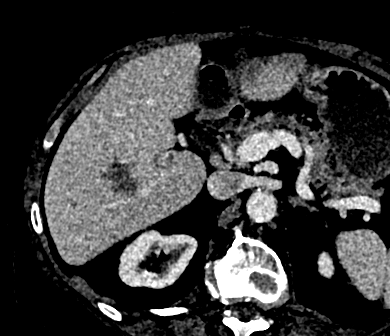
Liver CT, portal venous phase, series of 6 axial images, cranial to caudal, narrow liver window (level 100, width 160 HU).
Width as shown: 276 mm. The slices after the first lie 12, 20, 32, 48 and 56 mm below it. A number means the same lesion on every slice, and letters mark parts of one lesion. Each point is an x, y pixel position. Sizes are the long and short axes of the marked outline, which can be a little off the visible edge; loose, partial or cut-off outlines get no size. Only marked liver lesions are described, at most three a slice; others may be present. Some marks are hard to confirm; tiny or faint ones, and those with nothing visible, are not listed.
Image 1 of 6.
(1) An oval hypoattenuating, poorly enhancing lesion is seen in the right hepatic lobe. It is larger on the slices below. It measures about 60 HU against about 110 HU in the liver around it. Location on the image: (120, 176).
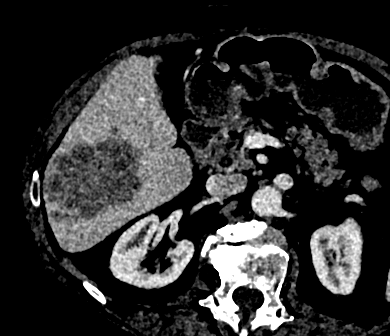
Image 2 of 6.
(1) There is an oval hypoattenuating mass lesion in the right lobe, measuring about 7.7 x 5.3 cm. It is hypoattenuating to the liver parenchyma by about 45 HU (65 versus 110 HU).
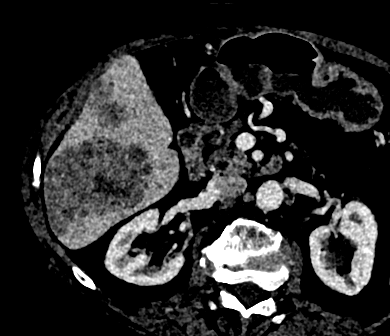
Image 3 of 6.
This slice shows two marked areas that join into one lesion outside it. (1a) Hypoattenuating part, 8.6 x 5.9 cm, in the right liver lobe, at (96, 177). (1b) Hypoattenuating part, in the right liver lobe, toward the front, at (111, 114). Part 1a's attenuation is about 65 HU; the adjacent liver is about 105 HU.
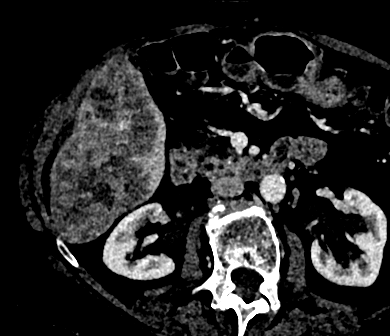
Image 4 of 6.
(1) There is a mass mainly in the right lobe, subcapsular, measuring about 13.4 x 7.0 cm. It is partially enhancing, ranging from about 35 to 95 HU.
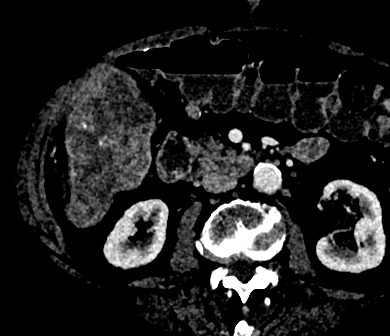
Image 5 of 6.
(1) A lesion is seen mostly in the right hepatic lobe; it measures about 11.2 x 6.1 cm on this slice. It is partially enhancing, ranging from about 35 to 85 HU.
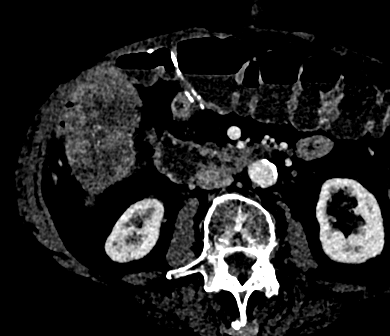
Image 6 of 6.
(1) Mass lesion mainly in the right lobe, subcapsular, about 8.0 x 5.0 cm. It enhances unevenly, from about 40 to 85 HU.
Impression: Marked liver lesions in the right lobe, with areas that join one another between slices.